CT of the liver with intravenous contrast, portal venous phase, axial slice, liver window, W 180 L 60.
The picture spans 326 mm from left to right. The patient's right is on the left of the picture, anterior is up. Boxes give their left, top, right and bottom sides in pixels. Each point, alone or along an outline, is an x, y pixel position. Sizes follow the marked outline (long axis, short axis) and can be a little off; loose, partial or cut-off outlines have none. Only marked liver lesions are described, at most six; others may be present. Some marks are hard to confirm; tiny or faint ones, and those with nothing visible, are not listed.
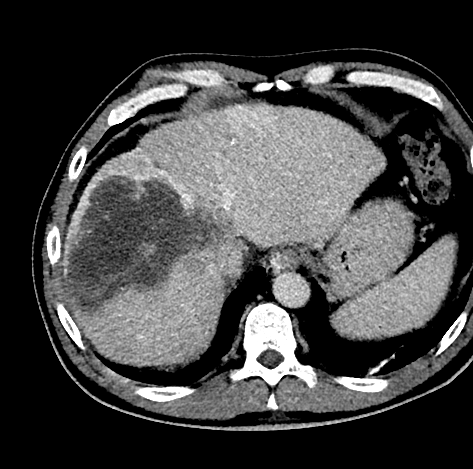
- Findings: This slice shows a hypoattenuating lesion mostly in the right hepatic lobe, about 124 by 83 mm.
- Appearance: Its attenuation is about 25 HU; the adjacent liver is about 85 HU.
- Position: left=65, top=176, right=231, bottom=314.
- Impression: Hypoattenuating lesion mostly in the right hepatic lobe, up to 12.4 cm here.